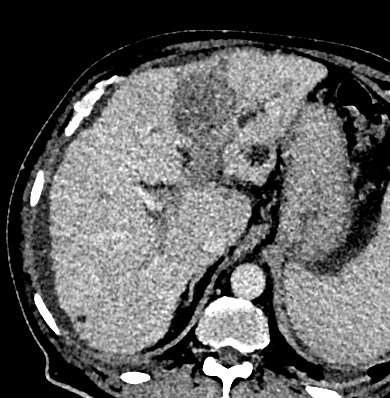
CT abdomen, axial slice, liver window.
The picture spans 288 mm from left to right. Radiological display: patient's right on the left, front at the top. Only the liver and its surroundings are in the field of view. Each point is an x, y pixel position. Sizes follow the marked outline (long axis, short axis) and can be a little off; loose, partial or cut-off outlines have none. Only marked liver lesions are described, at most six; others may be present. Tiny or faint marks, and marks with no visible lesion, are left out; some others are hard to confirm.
Description: Three marked liver lesions are seen on this slice. (1) Large hypoattenuating mass, in the left liver lobe, at (204, 110). (2) Rounded hypoattenuating focal lesion, 1.9 x 1.7 cm, in the left liver lobe, at (258, 154). (3) 0.8 x 0.6 cm hypoattenuating focal lesion in the right hepatic lobe, toward the back, at (81, 318). Lesion 3 is too small to characterize. Lesion 1 measures about 55 HU against about 80 HU in the liver around it.
IMPRESSION: Multiple liver lesions in both lobes. All are hypoattenuating to the liver.